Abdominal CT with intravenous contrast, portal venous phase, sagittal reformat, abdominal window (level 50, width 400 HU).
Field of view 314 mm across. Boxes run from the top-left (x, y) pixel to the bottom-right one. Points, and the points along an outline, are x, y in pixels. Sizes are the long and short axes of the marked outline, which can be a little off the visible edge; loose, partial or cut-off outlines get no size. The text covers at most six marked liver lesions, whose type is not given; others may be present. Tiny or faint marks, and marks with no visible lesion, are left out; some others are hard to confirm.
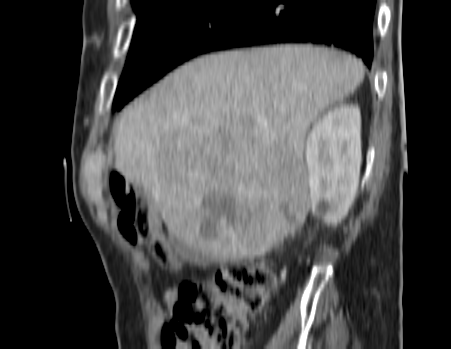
There is a large hypoattenuating mass lesion in the right hepatic lobe, subcapsular. It measures about 85 HU against about 105 HU in the liver around it. It enhances unevenly, from about 40 to 105 HU. Location on the image: (223, 194).